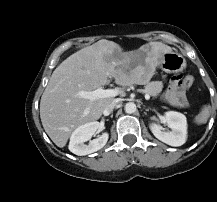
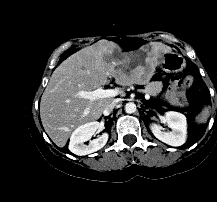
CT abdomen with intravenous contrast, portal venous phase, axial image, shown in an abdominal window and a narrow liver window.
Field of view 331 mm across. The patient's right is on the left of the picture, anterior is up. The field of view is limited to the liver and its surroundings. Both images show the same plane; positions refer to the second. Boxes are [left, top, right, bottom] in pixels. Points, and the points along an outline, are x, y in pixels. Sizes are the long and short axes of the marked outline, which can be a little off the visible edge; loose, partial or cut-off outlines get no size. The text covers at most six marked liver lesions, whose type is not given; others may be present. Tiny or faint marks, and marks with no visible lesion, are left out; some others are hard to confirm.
Description: Two focal liver lesions are marked on this slice. (1) Large poorly enhancing, hypoattenuating mass mainly in the left lobe, at (125, 63). (2) Hypoattenuating focal lesion, 0.8 cm, in the left lobe, within [158, 58, 162, 61]. Lesion 2 is too small to characterize. Lesion 1 measures about 60 HU against about 90 HU in the liver around it. It could be a cluster of lesions or two adjacent lesions that have merged.
Conclusion: Multiple liver lesions in the left lobe.